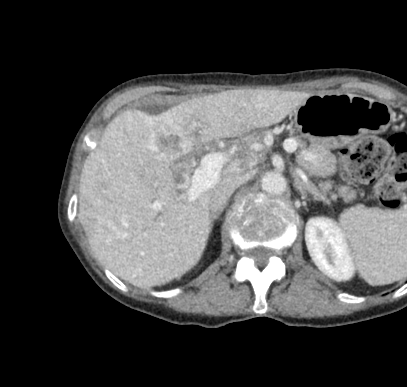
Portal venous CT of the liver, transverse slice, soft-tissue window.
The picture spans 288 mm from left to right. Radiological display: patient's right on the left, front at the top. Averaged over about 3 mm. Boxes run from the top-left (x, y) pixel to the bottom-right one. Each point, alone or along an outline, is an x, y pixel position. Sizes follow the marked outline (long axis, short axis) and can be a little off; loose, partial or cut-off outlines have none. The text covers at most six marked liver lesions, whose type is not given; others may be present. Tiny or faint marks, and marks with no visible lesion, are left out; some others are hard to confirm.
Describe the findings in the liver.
An oval hypoattenuating lesion is seen in the right liver lobe, toward the front. It is larger on the slices below.
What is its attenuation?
It is hypoattenuating to the liver parenchyma by about 55 HU (80 versus 135 HU). Its margin is well defined.
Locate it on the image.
Position: (171, 144).